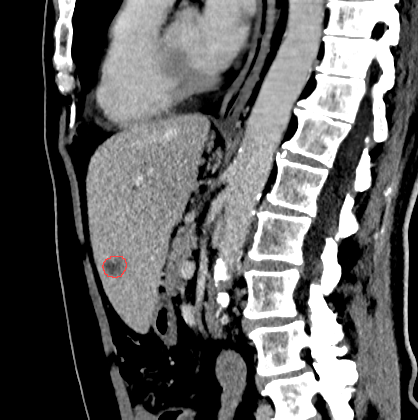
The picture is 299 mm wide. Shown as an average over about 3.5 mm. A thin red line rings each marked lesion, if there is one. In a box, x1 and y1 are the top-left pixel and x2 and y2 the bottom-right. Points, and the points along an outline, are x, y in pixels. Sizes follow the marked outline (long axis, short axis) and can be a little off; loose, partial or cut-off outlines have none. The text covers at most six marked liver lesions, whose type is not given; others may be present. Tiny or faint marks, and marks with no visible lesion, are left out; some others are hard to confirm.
CT abdomen with intravenous contrast, portal venous phase, sagittal reformatted image, liver window, W 200 L 80.
A rounded hypoattenuating, poorly enhancing focal lesion is seen in the left lobe; it measures about 16 by 14 mm on this plane. It is hypoattenuating to the liver parenchyma by about 45 HU (55 versus 100 HU).